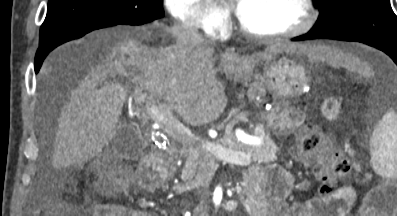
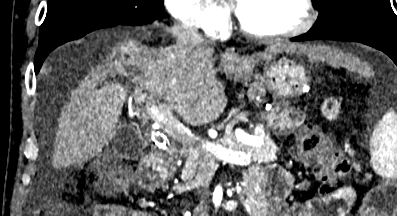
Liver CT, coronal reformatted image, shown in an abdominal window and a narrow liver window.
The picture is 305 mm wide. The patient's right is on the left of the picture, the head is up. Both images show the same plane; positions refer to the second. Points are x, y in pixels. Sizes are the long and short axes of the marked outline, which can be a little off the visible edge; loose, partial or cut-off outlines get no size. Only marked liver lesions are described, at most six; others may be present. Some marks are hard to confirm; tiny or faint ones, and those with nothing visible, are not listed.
{"findings": "This plane shows a hypoattenuating mass lesion in the right hepatic lobe.", "appearance": "Its attenuation is about 45 HU; the adjacent liver is about 70 HU. Its attenuation is heterogeneous, from about 5 to 85 HU. It could be a cluster of lesions or two adjacent lesions that have merged.", "position": "(120, 77).", "impression": "Hypoattenuating mass lesion in the right hepatic lobe on this plane."}